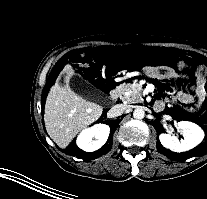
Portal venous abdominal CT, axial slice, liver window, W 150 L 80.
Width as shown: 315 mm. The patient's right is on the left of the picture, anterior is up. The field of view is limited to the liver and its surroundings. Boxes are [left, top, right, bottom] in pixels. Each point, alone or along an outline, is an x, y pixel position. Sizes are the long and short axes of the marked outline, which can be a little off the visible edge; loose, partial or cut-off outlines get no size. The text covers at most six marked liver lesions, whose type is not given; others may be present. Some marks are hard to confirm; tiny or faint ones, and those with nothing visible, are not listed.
- Findings: There is an oval hypoattenuating focal lesion in the right hepatic lobe, measuring about 23 x 17 mm.
- Appearance: Its attenuation is about 60 HU; the adjacent liver is about 105 HU.
- Position: Its outline runs through 63,72 67,74 67,82 65,85 61,86 58,84 57,80 60,74.
- Impression: Oval hypoattenuating focal lesion in the right hepatic lobe, up to 2.3 cm here.